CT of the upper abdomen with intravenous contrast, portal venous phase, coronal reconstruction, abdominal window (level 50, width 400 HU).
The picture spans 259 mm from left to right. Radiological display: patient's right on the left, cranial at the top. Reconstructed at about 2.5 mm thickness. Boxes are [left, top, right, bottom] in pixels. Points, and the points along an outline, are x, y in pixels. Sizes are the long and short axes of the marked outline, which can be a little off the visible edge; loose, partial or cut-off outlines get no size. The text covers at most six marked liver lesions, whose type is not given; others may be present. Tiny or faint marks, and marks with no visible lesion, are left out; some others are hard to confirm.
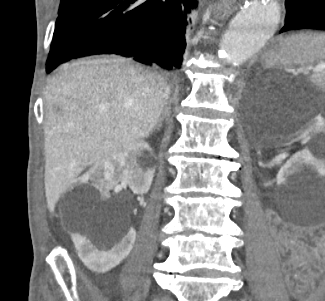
{"findings": "A hypoattenuating lesion is seen in the right lobe; it measures about 8 x 5 mm on this plane. It is too small to characterize.", "position": "[53, 107, 62, 112].", "impression": "Hypoattenuating lesion, 8 mm, in the right lobe."}